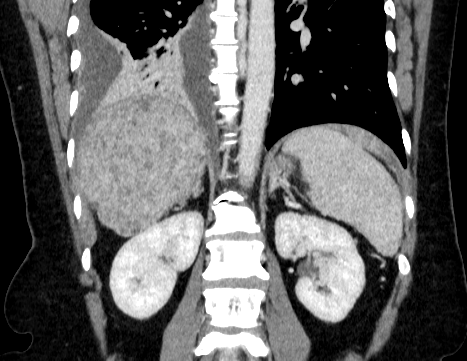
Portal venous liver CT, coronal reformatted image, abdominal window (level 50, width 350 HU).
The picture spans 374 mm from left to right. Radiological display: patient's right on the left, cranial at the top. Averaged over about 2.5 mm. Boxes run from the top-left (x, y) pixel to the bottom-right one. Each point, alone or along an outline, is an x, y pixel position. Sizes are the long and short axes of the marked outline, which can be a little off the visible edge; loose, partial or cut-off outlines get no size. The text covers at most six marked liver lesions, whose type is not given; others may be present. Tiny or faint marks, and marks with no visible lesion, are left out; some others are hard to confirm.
{"findings": "Large lesion in the right lobe.", "position": "(137, 135).", "impression": "Large lesion in the right lobe."}